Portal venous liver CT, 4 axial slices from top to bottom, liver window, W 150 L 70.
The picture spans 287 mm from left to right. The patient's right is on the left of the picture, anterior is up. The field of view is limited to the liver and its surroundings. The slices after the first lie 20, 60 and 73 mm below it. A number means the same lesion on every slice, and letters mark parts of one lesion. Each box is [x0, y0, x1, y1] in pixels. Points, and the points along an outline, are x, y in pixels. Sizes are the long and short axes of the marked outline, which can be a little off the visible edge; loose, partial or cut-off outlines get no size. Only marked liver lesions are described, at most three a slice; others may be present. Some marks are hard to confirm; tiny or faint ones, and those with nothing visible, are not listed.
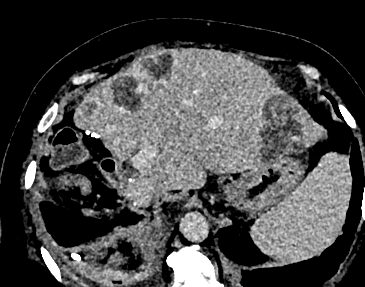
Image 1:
Four marked liver lesions are seen on this slice. (1) Hypoattenuating, poorly enhancing lesion, 56 by 36 mm, in the liver, within [260, 95, 304, 164]. (2) 30 by 24 mm poorly enhancing, hypoattenuating mass in the liver, within [112, 77, 141, 110]. (3) 24 by 19 mm hypoattenuating, poorly enhancing lesion in the liver, within [143, 53, 172, 78]. Lesion 1's attenuation is about 50 HU; the adjacent liver is about 80 HU.
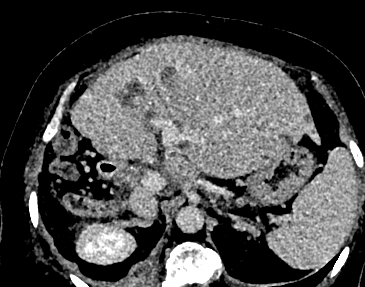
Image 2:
Two marked liver lesions are seen on this slice. (2) Poorly enhancing, hypoattenuating focal lesion, 22 by 15 mm, in the liver, within [117, 81, 143, 105]. (3) Ovoid hypoattenuating lesion, in the liver, at (167, 75). This slice passes near its lower end. Lesion 2 measures about 45 HU against about 85 HU in the liver around it.
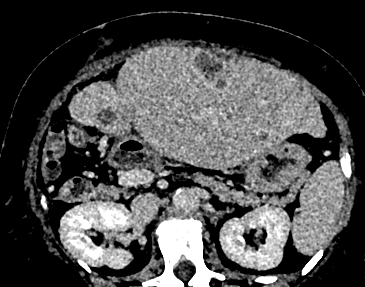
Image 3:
Three marked liver lesions are seen on this slice. (4) Lobulated poorly enhancing, hypoattenuating lesion in the liver, 32 by 17 mm overall, within [195, 52, 224, 86]. (5) 15 by 12 mm rounded poorly enhancing, hypoattenuating lesion in the liver, within [97, 109, 115, 124]. (6) 6 by 4 mm hypoattenuating lesion in the liver, within [260, 134, 266, 139]. At this size, lesion 6 is too small to characterize. Lesion 4's attenuation is about 45 HU; the adjacent liver is about 80 HU. It could be a cluster of lesions or two adjacent lesions that have merged.
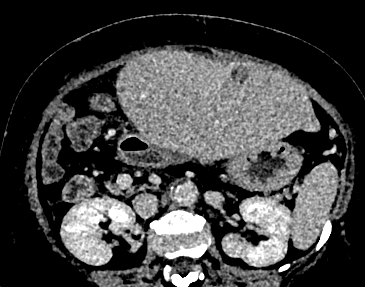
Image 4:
(7) Round hypoattenuating lesion in the liver, about 14 by 12 mm. It measures about 60 HU against about 80 HU in the liver around it. Location on the image: [231, 66, 247, 81].
Conclusion: The scan holds more than 15 marked liver lesions. The largest is 5.4 x 6.3 x 5.3 cm in extent (transverse x anteroposterior x craniocaudal), about 51 mL.